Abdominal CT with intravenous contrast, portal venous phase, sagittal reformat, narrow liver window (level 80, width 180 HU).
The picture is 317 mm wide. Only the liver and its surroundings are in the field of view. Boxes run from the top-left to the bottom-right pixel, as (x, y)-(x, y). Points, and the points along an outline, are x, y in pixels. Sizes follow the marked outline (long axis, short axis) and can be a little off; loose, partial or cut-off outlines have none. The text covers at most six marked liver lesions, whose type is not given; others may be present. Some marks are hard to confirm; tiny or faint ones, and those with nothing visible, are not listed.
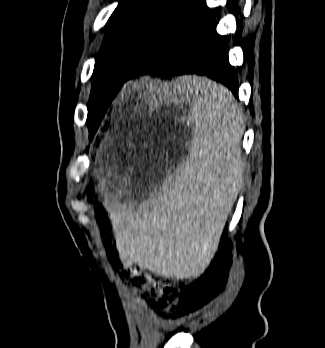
- Findings: There is a large poorly enhancing, hypoattenuating lesion in the right liver lobe.
- Appearance: Its attenuation is about 35 HU; the adjacent liver is about 85 HU.
- Position: (150, 142).
- Impression: Large poorly enhancing, hypoattenuating lesion in the right liver lobe.